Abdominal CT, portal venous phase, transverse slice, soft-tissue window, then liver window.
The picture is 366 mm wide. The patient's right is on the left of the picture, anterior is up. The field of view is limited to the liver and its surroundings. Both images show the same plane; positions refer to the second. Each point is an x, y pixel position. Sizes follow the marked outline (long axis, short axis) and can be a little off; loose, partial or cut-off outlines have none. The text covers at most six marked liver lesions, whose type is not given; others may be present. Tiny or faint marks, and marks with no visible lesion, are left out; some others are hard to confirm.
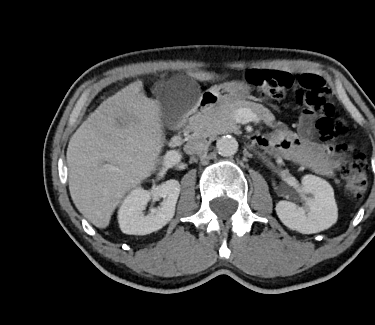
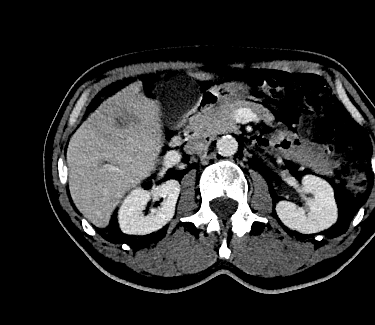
This slice shows an oval hypoattenuating lesion in the right liver lobe, toward the front. This slice passes near its lower end. Its attenuation is about 65 HU; the adjacent liver is about 85 HU. Position: (124, 119).